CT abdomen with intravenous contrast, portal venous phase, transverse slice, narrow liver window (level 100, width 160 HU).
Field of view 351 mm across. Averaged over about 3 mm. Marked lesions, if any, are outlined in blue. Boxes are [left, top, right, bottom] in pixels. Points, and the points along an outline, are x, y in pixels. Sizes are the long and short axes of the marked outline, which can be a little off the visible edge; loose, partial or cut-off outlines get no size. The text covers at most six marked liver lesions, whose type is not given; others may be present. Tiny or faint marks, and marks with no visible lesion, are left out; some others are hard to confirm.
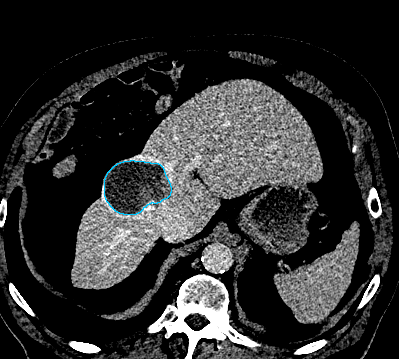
On this image: Hypoattenuating, poorly enhancing mass in the liver, about 5.9 x 4.7 cm. It is hypoattenuating to the liver parenchyma by about 70 HU (45 versus 115 HU). It is well defined.
Impression: Hypoattenuating, poorly enhancing mass, 5.9 cm, in the liver.